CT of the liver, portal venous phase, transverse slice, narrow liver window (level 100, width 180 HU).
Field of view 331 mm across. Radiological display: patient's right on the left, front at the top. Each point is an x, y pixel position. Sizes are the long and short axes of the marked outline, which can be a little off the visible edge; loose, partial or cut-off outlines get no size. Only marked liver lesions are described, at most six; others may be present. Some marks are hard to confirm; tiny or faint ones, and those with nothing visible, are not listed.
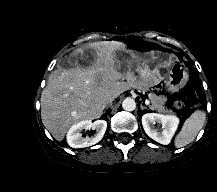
There are three marked areas on this slice; they are parts of two liver lesions. (1a) Lobulated hypoattenuating part in the left hepatic lobe, 85 x 39 mm overall, at (125, 61). (1b) Hypoattenuating part, 61 x 32 mm, in the liver, at (85, 59). (2) Rounded hypoattenuating focal lesion, 12 x 12 mm, in the left liver lobe, at (163, 71). Part 1a is hypoattenuating to the liver parenchyma by about 35 HU (70 versus 105 HU). Its outline is notched, as when neighboring lesions touch.